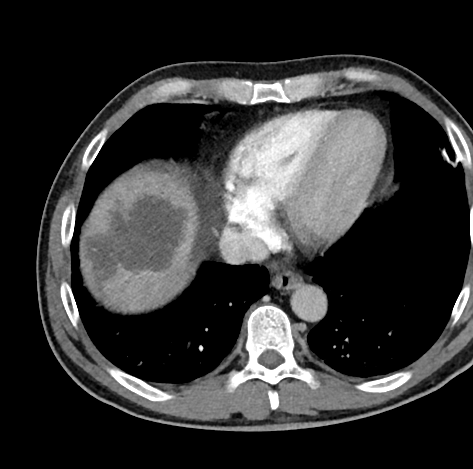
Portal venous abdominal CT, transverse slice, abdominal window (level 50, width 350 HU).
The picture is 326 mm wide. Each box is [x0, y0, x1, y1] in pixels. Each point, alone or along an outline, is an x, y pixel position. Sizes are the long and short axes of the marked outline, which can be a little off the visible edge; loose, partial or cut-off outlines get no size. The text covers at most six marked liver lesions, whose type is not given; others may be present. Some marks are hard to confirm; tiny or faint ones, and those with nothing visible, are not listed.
- Findings: There is a lobulated hypoattenuating lesion mostly in the right hepatic lobe, measuring about 8.4 x 5.6 cm overall.
- Appearance: Its attenuation is about 15 HU; the adjacent liver is about 75 HU. Its outline is notched, as when neighboring lesions touch.
- Position: Its bounding box is [84, 196, 186, 289].
- Impression: Lobulated hypoattenuating lesion mostly in the right hepatic lobe, 8.4 cm on this slice.